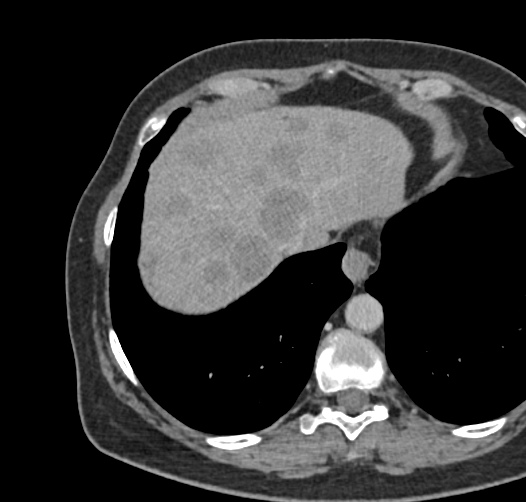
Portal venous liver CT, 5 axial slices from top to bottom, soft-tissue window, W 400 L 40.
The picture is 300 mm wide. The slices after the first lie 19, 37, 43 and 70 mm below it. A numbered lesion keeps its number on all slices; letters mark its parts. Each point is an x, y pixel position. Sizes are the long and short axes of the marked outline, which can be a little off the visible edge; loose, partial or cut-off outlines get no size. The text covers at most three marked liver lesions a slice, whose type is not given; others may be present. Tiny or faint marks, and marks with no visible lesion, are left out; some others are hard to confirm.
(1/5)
There are five marked areas on this slice; they are parts of three liver lesions. (1a) Hypoattenuating part in the liver, 7.4 x 3.7 cm overall, at (248, 256). (1b) Hypoattenuating part mostly in the left hepatic lobe, at (283, 158). (2a) Mildly hypoattenuating part, in the liver, at (201, 153). This slice passes near its upper end. Part 1a is hypoattenuating to the liver parenchyma by about 20 HU (60 versus 80 HU). It may consist of adjoining lesions.
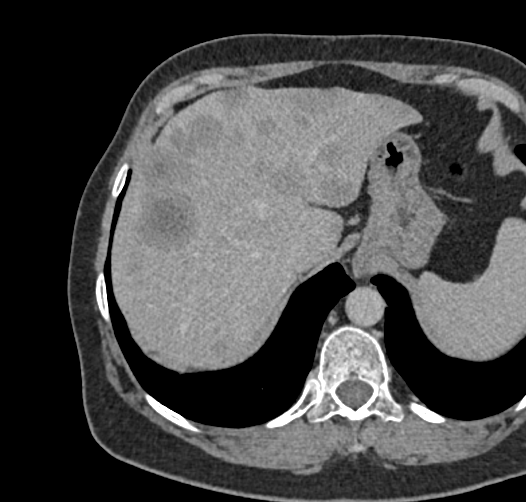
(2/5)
There are at least eight marked areas on this slice; they are parts of at least six liver lesions. (2a) Hypoattenuating part mainly in the right lobe, 8.2 x 3.7 cm overall, at (168, 219). (1) Hypoattenuating lesion in the liver, at (289, 180). This slice passes near its lower end. (3a) Hypoattenuating part, 2.9 x 1.5 cm, in the left hepatic lobe, subcapsular, at (307, 105). Part 2a measures about 50 HU against about 80 HU in the liver around it. Its outline is notched, as when neighboring lesions touch.
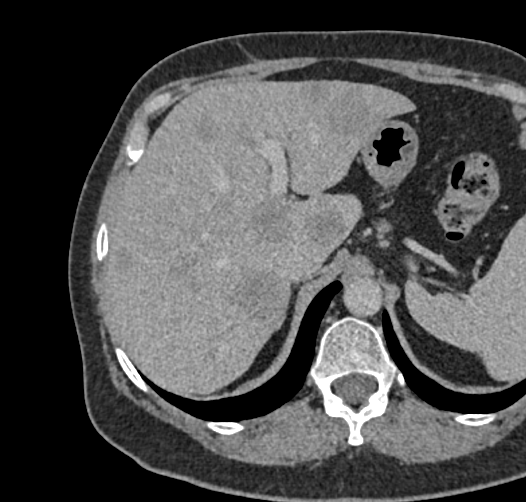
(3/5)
There are at least eight marked areas on this slice; they are parts of at least seven liver lesions. (3) Faintly hypoattenuating mass lesion, 4.4 x 3.0 cm, in the left hepatic lobe, subcapsular, at (346, 112). (4) 3.4 x 3.0 cm round hypoattenuating mass lesion in the right hepatic lobe, at (259, 295). (5) Round hypoattenuating focal lesion, 2.7 x 2.6 cm, in the liver, at (271, 220). Lesion 3 measures about 60 HU against about 75 HU in the liver around it.
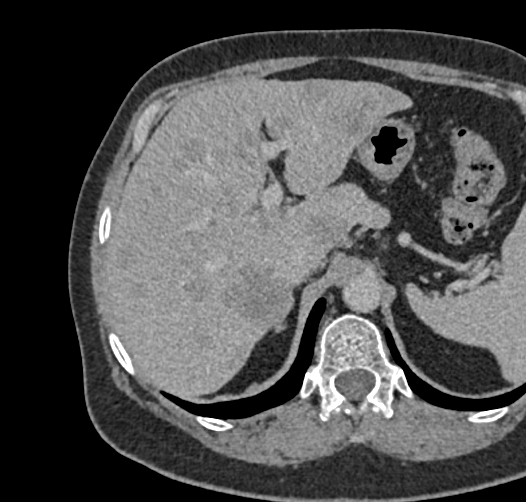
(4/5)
There are at least nine marked areas on this slice; they are parts of at least eight liver lesions. (4) Round poorly enhancing, hypoattenuating mass, 3.9 x 3.4 cm, mainly in the right lobe, at (256, 294). (3a) Faintly hypoattenuating part, in the left lobe, at (349, 116). (6) 2.3 x 1.7 cm hypoattenuating lesion in the liver, at (325, 229). Lesion 4's attenuation is about 50 HU; the adjacent liver is about 80 HU.
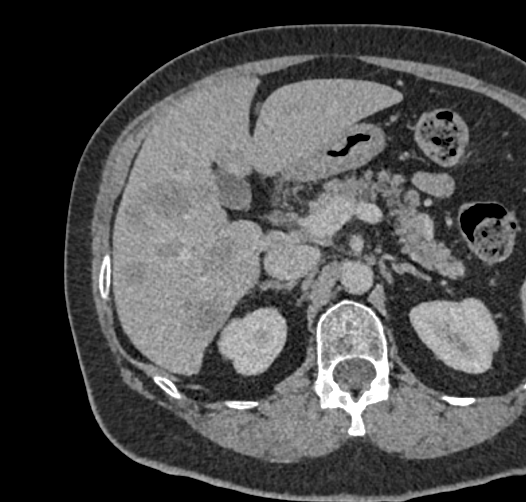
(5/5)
There are at least five marked areas on this slice; they are parts of at least four liver lesions. (7a) Lobulated hypoattenuating part in the right lobe, at (169, 199). (8) Hypoattenuating, poorly enhancing lesion, in the right liver lobe, at (201, 317). (7b) Hypoattenuating part, 2.4 x 1.6 cm, in the right lobe, at (220, 256). Part 7a measures about 55 HU against about 80 HU in the liver around it. It could be a cluster of lesions or two adjacent lesions that have merged.
Summary: The scan holds more than 15 marked liver lesions in both lobes. The largest has a longest axial diameter of 85 mm over all slices, spans 65 mm from top to bottom and holds about 60 mL.